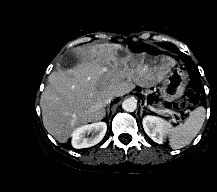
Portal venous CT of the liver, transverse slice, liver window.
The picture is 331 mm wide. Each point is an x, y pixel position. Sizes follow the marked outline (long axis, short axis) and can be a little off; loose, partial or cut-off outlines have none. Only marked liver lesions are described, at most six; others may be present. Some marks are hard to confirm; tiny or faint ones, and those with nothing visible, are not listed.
Description: One marked liver lesion appears as two separate parts on this slice. (1a) Large hypoattenuating part in the left lobe, at (123, 59). (1b) 4.1 x 2.6 cm hypoattenuating, poorly enhancing part mainly in the right lobe, at (69, 60). Part 1a measures about 80 HU against about 100 HU in the liver around it. Its outline is notched, as when neighboring lesions touch.